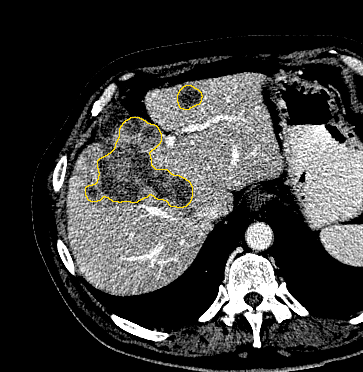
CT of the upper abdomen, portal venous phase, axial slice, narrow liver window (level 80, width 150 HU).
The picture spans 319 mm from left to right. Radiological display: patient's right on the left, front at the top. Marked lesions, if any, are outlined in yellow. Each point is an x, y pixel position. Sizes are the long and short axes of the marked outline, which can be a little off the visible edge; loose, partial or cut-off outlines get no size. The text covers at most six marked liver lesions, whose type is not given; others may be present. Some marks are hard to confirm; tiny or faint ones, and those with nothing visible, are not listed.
{"findings": "Two marked liver lesions are seen on this slice. (1) Hypoattenuating, poorly enhancing lesion mostly in the right hepatic lobe, 9.3 x 7.4 cm overall, at (126, 174). (2) Round poorly enhancing, hypoattenuating lesion, 2.1 x 1.9 cm, mainly in the left lobe, at (188, 96).", "appearance": "Lesion 1's attenuation is about 50 HU; the adjacent liver is about 90 HU. It may consist of adjoining lesions.", "impression": "Multiple liver lesions in both lobes, up to 9.3 cm here."}